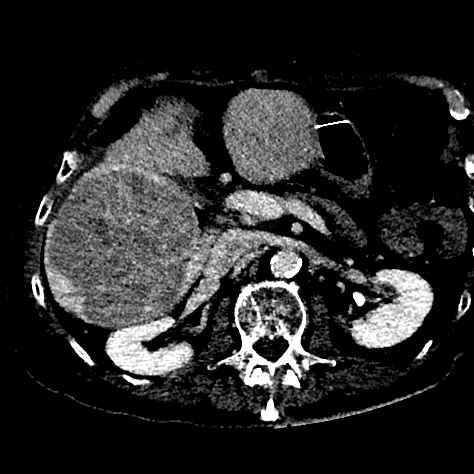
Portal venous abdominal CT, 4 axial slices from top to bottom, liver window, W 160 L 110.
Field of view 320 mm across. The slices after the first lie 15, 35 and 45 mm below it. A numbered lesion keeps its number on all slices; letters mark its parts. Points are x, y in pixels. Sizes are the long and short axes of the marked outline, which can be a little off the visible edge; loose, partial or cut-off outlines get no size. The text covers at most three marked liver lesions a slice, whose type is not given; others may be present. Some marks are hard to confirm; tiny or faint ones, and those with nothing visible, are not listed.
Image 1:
Two focal liver lesions are marked on this slice. (1) Hypoattenuating lesion, 107 x 98 mm, mainly in the right lobe, at (121, 242). (2) Hypoattenuating focal lesion in the liver, at (184, 120). Lesion 1 is hypoattenuating to the liver parenchyma by about 25 HU (95 versus 120 HU).
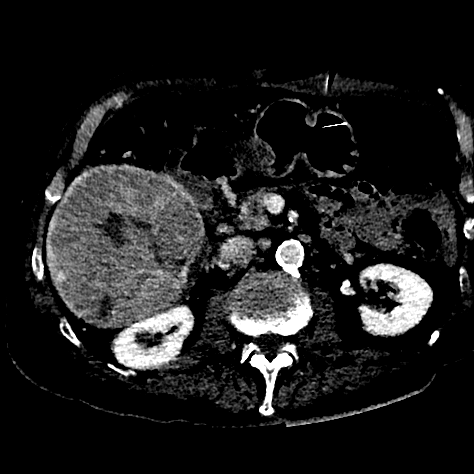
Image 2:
(1) Rounded lesion mostly in the right hepatic lobe, subcapsular, about 114 x 104 mm.
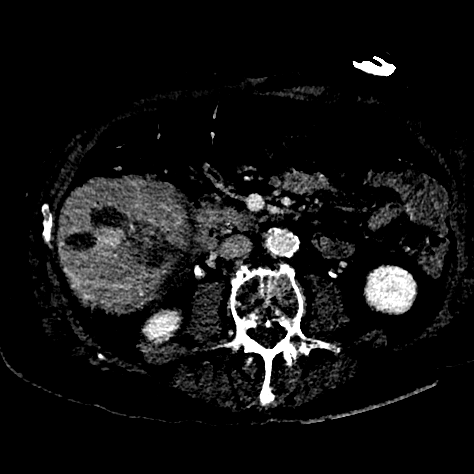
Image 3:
(1) Mass lesion in the right lobe, about 103 x 84 mm. It enhances only in part, measuring from about 35 to 115 HU.
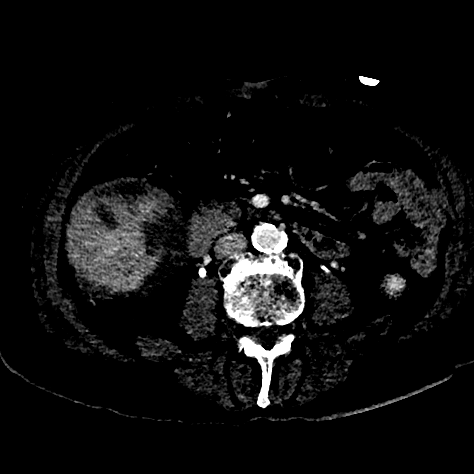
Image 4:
(1) This slice shows a rounded mass lesion in the right lobe, subcapsular, about 82 x 73 mm. It enhances only in part, measuring from about 25 to 110 HU.
Summary: These slices show two marked liver lesions. The largest is 10.5 x 11.4 x 13.0 cm in extent (transverse x anteroposterior x craniocaudal), about 620 mL.